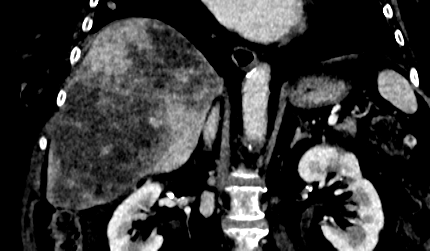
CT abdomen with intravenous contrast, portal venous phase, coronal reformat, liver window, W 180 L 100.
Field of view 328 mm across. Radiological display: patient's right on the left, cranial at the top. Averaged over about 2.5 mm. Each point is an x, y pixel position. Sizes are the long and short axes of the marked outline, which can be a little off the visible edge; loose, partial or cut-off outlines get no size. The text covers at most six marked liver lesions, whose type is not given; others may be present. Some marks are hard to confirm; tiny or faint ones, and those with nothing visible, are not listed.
This plane shows a large lobulated hypoattenuating lesion in the right liver lobe, abutting the liver capsule. It measures about 50 HU against about 110 HU in the liver around it. It enhances only in part, measuring from about 30 to 85 HU. It may consist of adjoining lesions. It lies at (111, 130).